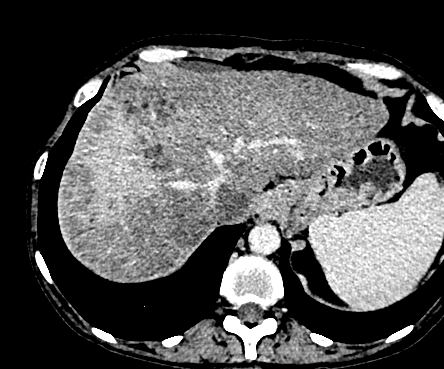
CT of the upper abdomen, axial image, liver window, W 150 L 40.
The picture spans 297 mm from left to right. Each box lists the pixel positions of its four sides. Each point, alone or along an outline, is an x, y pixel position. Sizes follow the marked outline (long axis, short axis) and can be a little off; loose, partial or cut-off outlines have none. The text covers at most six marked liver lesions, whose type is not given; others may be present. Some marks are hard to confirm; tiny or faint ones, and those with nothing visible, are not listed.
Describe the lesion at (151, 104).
Slightly hypoattenuating mass lesion in the liver, about 50 x 34 mm. Its attenuation is about 45 HU; the adjacent liver is about 55 HU.
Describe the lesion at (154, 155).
Hypoattenuating lesion in the liver. It measures about 30 HU against about 65 HU in the liver around it.
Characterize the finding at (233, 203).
Hypoattenuating focal lesion in the liver. This slice passes near its upper end. Its attenuation is about 25 HU; the adjacent liver is about 50 HU.